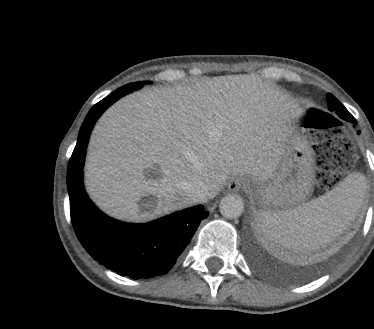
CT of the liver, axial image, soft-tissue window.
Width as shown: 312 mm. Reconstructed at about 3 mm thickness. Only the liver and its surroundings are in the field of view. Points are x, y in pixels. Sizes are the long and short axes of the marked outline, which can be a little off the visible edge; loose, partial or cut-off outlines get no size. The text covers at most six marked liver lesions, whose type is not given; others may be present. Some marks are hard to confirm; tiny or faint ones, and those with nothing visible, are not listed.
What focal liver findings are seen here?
Three marked liver lesions are seen on this slice. (1) Rounded hypoattenuating lesion, 1.8 x 1.6 cm, in the right hepatic lobe, at (147, 204). (2) Round hypoattenuating focal lesion, 1.8 x 1.5 cm, in the liver, at (154, 172). (3) Hypoattenuating lesion in the liver, at (178, 200). It is larger on the slices below.
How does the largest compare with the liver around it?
Lesion 1's attenuation is about 30 HU; the adjacent liver is about 85 HU.